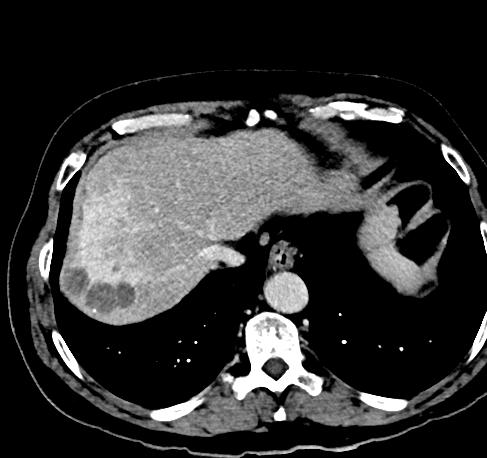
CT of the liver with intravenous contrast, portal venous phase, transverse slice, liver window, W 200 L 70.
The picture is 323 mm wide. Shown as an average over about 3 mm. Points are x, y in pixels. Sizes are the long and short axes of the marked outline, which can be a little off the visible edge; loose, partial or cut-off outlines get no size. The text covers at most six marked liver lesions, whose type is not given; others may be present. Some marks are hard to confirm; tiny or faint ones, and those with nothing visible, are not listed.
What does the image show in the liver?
There is a poorly enhancing, hypoattenuating lesion in the right lobe, posteriorly, measuring about 50 x 20 mm overall.
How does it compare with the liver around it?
It is hypoattenuating to the liver parenchyma by about 50 HU (55 versus 105 HU). Its outline is notched, as when neighboring lesions touch.